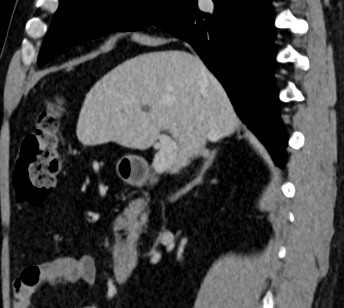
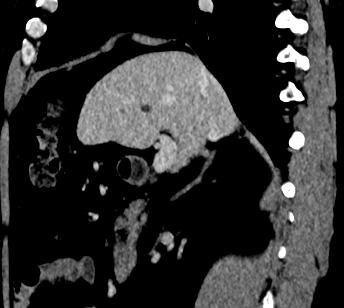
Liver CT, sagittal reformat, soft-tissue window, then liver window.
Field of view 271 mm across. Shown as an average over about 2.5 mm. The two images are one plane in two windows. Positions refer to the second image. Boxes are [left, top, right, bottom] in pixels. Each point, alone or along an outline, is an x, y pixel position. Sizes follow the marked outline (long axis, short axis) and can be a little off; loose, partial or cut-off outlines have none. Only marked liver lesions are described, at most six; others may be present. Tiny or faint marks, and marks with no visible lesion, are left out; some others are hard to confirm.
On this image: A hypoattenuating lesion is seen in the liver; it measures about 9 by 7 mm on this plane. At this size it is too small to characterize. Its bounding box is [141, 104, 150, 112].
IMPRESSION: Hypoattenuating lesion in the liver, 9 mm on this plane.